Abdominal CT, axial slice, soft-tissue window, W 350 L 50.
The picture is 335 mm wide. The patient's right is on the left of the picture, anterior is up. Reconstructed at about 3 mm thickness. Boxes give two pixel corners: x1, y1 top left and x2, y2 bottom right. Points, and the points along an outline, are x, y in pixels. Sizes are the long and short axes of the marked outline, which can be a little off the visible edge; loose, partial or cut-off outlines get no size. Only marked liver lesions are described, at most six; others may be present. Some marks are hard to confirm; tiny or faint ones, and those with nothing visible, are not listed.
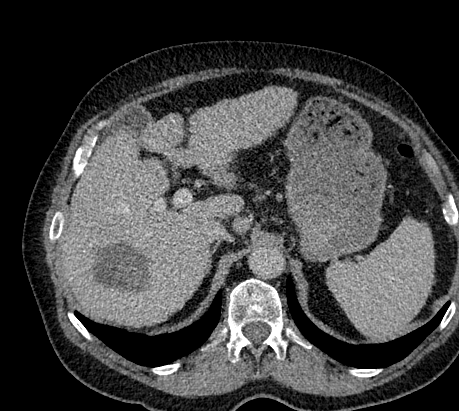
On this image: Hypoattenuating mass lesion in the right liver lobe, toward the back, about 4.6 x 3.6 cm. Its attenuation is about 30 HU; the adjacent liver is about 80 HU. Its edge follows 119,242 124,242 130,245 143,254 148,260 149,280 148,285 145,289 138,292 123,291 113,287 106,287 95,281 92,268 95,261 96,251 99,248 109,244.
IMPRESSION: Hypoattenuating mass lesion in the right liver lobe, up to 4.6 cm here.